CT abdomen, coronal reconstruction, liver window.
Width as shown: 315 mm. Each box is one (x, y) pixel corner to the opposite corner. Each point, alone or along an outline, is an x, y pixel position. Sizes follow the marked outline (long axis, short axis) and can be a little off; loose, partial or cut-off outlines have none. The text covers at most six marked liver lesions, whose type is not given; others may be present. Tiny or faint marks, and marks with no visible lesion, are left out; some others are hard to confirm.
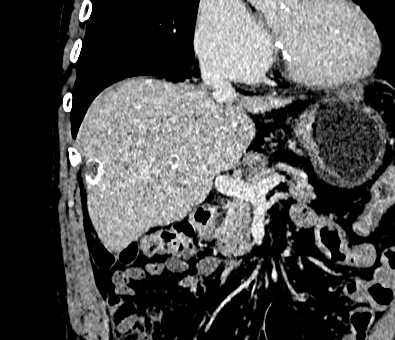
{"findings": "Hypoattenuating lesion in the right lobe.", "appearance": "It measures about 35 HU against about 80 HU in the liver around it.", "position": "(92, 168).", "impression": "Hypoattenuating lesion in the right lobe on this plane."}